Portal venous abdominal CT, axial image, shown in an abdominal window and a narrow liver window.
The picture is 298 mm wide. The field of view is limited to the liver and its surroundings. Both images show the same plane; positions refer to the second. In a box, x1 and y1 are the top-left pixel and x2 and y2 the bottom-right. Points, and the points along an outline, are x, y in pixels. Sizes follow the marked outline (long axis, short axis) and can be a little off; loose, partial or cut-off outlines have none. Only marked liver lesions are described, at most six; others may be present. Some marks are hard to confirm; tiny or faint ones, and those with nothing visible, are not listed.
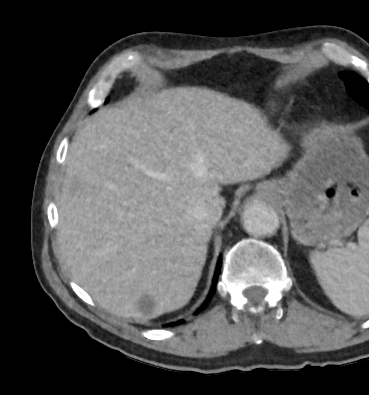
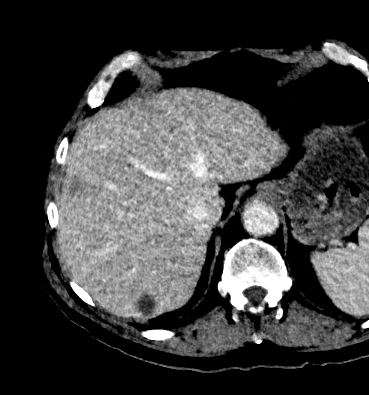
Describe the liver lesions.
Two focal liver lesions are marked on this slice. (1) Rounded hypoattenuating lesion, 18 x 16 mm, in the right lobe, toward the back, within x1=137 y1=294 x2=155 y2=315. (2) Hypoattenuating lesion in the right hepatic lobe, at (76, 186). It is larger on the slices below.
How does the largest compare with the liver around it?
Lesion 1's attenuation is about 30 HU; the adjacent liver is about 85 HU.